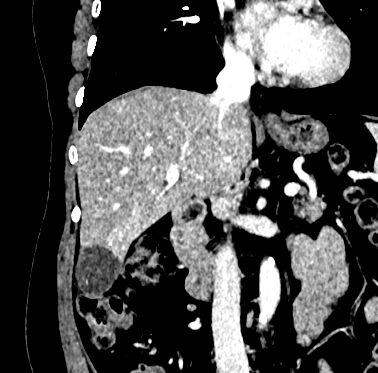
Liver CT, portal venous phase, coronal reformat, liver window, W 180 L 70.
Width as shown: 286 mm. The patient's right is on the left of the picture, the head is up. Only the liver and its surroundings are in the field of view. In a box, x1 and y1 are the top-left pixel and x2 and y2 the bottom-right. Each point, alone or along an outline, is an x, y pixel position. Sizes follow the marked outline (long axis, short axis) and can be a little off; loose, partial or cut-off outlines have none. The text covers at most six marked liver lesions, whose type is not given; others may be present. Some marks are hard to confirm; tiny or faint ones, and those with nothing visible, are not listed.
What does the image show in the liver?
There is a poorly enhancing, hypoattenuating mass lesion in the right liver lobe, measuring about 40 by 32 mm.
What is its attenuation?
It is hypoattenuating to the liver parenchyma by about 60 HU (35 versus 95 HU).
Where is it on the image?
Its bounding box is x1=76 y1=245 x2=121 y2=296.